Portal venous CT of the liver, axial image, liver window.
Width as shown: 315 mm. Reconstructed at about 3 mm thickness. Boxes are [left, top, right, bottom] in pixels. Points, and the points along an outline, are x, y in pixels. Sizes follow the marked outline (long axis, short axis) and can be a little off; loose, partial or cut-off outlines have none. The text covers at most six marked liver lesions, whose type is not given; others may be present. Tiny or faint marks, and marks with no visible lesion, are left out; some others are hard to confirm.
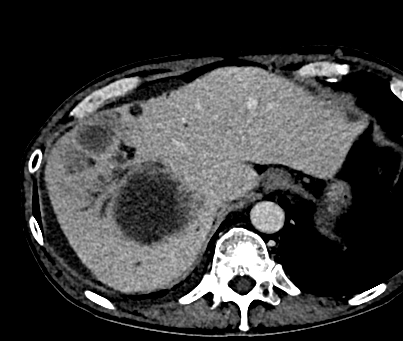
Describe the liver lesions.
This slice shows three marked areas, which belong to two liver lesions. (1a) 69 x 62 mm hypoattenuating part mainly in the right lobe, outline 144,164 154,164 160,166 173,179 178,181 192,192 201,201 200,206 194,211 187,223 179,231 152,243 143,243 128,236 117,222 115,216 115,199 120,187 125,182 128,175. (1b) 58 x 26 mm hypoattenuating part in the right liver lobe, outline 104,112 114,113 117,116 116,135 112,142 104,151 92,156 94,160 93,165 84,166 73,172 68,171 68,154 71,149 78,145 77,136 79,130 83,126 93,123 96,120 97,115. (2) 11 x 11 mm round hypoattenuating lesion in the liver, outline 134,103 139,104 142,108 142,112 137,116 132,115 129,111 130,106.
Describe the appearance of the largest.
Part 1a's attenuation is about 30 HU; the adjacent liver is about 85 HU.